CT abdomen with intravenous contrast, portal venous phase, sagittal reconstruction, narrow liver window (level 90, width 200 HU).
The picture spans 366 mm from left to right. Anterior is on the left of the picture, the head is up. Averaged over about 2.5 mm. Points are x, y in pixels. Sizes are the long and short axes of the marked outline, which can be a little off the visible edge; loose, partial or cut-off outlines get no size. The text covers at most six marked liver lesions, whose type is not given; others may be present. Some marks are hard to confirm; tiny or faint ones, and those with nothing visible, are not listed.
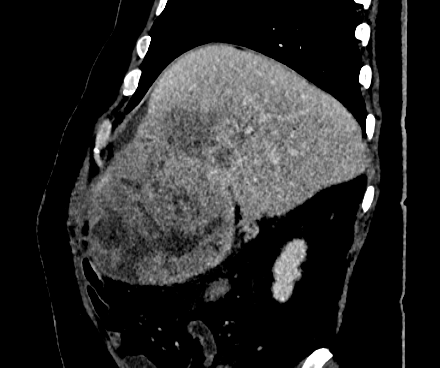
A large hypoattenuating lesion is seen mostly in the right hepatic lobe, abutting the liver capsule. Its attenuation is about 65 HU; the adjacent liver is about 95 HU. It is partially enhancing, ranging from about 20 to 90 HU. Position: (159, 220).